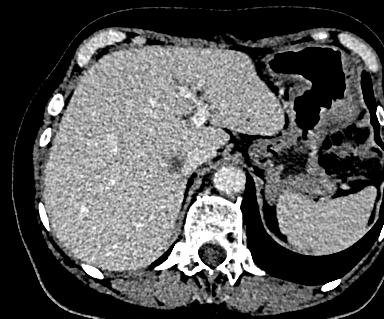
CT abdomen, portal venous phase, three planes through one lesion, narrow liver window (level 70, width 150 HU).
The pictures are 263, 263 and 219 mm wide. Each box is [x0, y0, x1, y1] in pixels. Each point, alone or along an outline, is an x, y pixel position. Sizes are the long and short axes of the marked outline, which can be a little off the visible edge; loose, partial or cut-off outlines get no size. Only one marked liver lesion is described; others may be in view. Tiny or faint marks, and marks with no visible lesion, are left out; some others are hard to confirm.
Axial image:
There is a poorly enhancing, hypoattenuating lesion in the liver, measuring about 1.3 x 1.2 cm. It measures about 50 HU against about 90 HU in the liver around it. It lies within [167, 157, 184, 173].
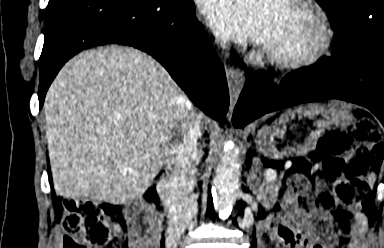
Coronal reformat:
Position: (176, 136).
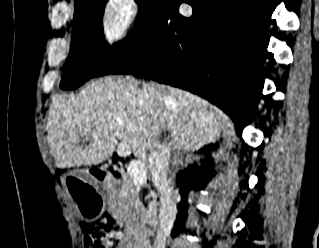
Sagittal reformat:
1.1 x 1.1 cm. It lies within [157, 128, 172, 143].
Summary: Poorly enhancing, hypoattenuating lesion in the liver.